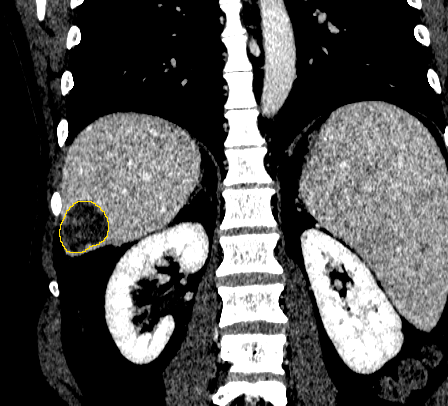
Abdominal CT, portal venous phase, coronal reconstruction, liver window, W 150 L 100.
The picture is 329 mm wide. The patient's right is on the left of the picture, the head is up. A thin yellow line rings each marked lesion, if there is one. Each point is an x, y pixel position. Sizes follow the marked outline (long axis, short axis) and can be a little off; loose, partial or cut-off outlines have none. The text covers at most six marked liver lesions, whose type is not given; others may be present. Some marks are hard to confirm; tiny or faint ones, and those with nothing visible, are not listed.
On this image: A round poorly enhancing, hypoattenuating mass is seen in the right lobe; it measures about 39 by 34 mm on this plane. It measures about 40 HU against about 115 HU in the liver around it.
Conclusion: Round poorly enhancing, hypoattenuating mass, 3.9 cm, in the right lobe.